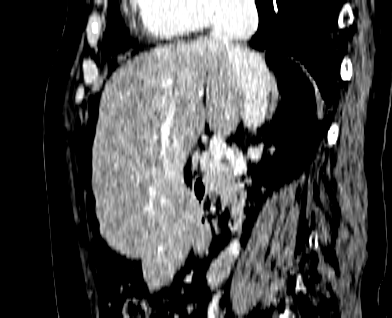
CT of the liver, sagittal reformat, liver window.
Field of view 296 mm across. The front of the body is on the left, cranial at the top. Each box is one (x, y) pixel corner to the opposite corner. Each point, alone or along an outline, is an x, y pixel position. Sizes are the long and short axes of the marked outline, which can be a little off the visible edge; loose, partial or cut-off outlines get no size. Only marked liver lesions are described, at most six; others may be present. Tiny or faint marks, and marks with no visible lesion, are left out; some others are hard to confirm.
Findings: Lobulated mildly hypoattenuating mass lesion in the liver. It is hypoattenuating to the liver parenchyma by about 15 HU (75 versus 90 HU). It may consist of adjoining lesions. It lies at (216, 69).
Summary: Lobulated mildly hypoattenuating mass lesion in the liver.